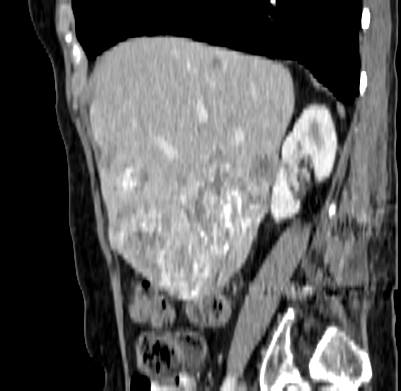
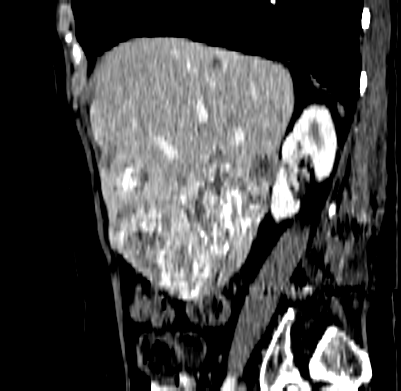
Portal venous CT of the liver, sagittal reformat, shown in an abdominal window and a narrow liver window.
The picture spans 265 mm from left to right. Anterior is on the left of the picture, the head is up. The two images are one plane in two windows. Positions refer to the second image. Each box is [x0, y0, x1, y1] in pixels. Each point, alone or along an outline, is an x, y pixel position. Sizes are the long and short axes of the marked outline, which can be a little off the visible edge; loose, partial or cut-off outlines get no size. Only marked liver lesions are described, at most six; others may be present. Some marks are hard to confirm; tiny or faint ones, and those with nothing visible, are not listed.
FINDINGS: There are four marked areas on this plane; they are parts of three liver lesions. (1a) Large heterogeneously enhancing part, mainly in the right lobe, abutting the liver capsule, at (188, 248). (2) Hypoattenuating focal lesion in the liver, at (107, 146). (1b) Hyperattenuating part, in the liver, at (128, 181). (3) Hypoattenuating lesion, in the liver, at (216, 63). Only its margin lies in this plane. Part 1a ranges from about 75 to 190 HU. It could be a cluster of lesions or two adjacent lesions that have merged.
Conclusion: Multiple liver lesions.